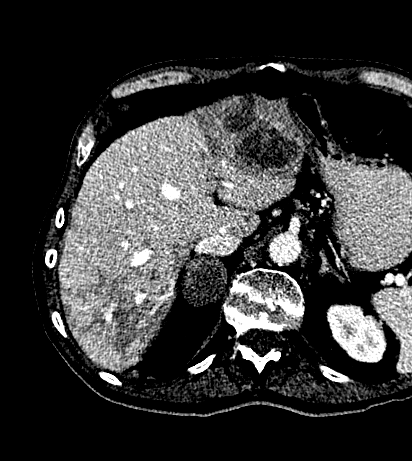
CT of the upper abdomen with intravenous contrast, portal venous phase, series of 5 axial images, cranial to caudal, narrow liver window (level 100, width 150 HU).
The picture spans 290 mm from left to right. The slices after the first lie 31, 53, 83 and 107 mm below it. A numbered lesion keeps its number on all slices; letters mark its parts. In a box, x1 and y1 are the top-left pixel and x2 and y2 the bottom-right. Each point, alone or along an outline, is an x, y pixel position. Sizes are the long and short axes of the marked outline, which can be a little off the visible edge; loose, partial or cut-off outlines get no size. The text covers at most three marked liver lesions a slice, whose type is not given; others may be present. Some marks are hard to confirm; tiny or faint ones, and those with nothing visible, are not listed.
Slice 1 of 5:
(1) A poorly enhancing, hypoattenuating lesion is seen in the left hepatic lobe; it measures about 63 x 38 mm overall on this slice. It measures about 55 HU against about 105 HU in the liver around it. Its outline is notched, as when neighboring lesions touch. Location on the image: x1=220 y1=96 x2=300 y2=176.
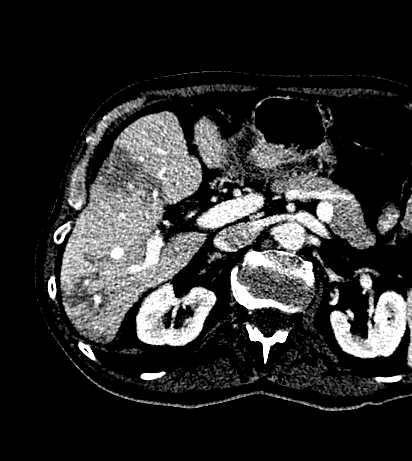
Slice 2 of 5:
Two focal liver lesions are marked on this slice. (2) 43 x 31 mm hypoattenuating mass in the right lobe, subcapsular, within x1=98 y1=148 x2=158 y2=194. (3) Lobulated hypoattenuating mass, in the right liver lobe, posteriorly, at (84, 298). Lesion 2 measures about 85 HU against about 120 HU in the liver around it.
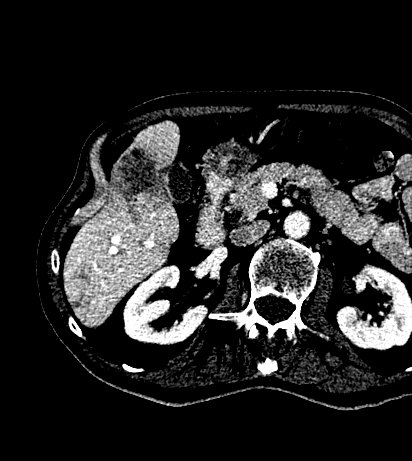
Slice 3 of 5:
Two focal liver lesions are marked on this slice. (2) Hypoattenuating lesion, in the right liver lobe, at (136, 179). (3) Heterogeneously enhancing lesion, in the right liver lobe, toward the back, at (83, 296). Lesion 2 is hypoattenuating to the liver parenchyma by about 50 HU (65 versus 115 HU). It is partially enhancing, ranging from about 35 to 120 HU.
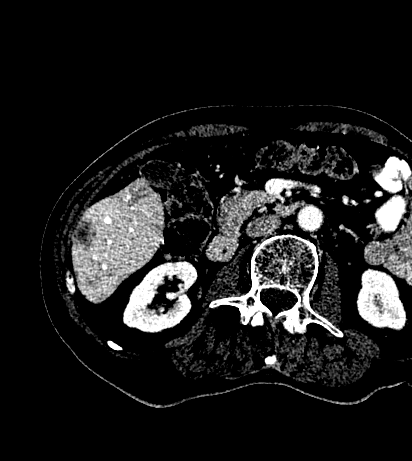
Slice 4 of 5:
(4) A hypoattenuating focal lesion is seen in the right liver lobe; it measures about 18 x 15 mm on this slice. It measures about 65 HU against about 130 HU in the liver around it. Location on the image: x1=75 y1=221 x2=95 y2=245.
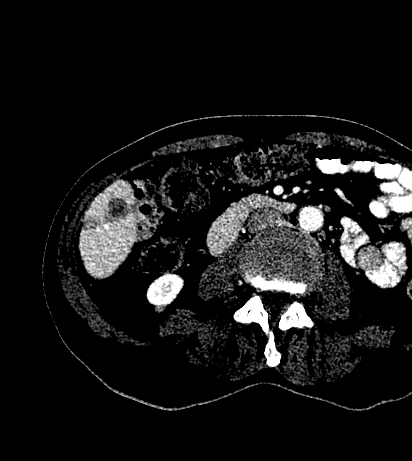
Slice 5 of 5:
(5) This slice shows a rounded hypoattenuating lesion in the right hepatic lobe, about 16 x 15 mm. It is hypoattenuating to the liver parenchyma by about 65 HU (60 versus 125 HU). Its bounding box is x1=107 y1=198 x2=127 y2=218.
IMPRESSION: These slices show five marked liver lesions in both lobes. The largest has a longest axial diameter of 67 mm over all slices, spans 54 mm from top to bottom and holds about 63 mL.